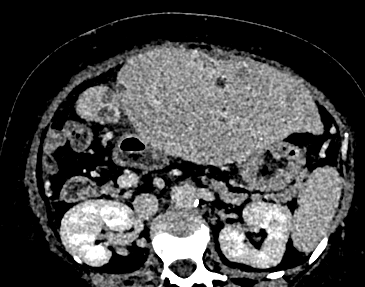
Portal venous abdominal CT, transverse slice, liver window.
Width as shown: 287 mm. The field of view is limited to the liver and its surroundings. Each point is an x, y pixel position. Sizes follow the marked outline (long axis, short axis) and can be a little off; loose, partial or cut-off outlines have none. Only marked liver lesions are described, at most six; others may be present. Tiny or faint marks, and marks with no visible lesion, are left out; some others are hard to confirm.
FINDINGS: At least four marked liver lesions are seen on this slice. (1) Poorly enhancing, hypoattenuating lesion, 1.3 x 1.0 cm, in the liver, at (105, 113). (2) 1.0 x 0.7 cm ovoid hypoattenuating focal lesion in the liver, at (108, 99). (3) Hypoattenuating lesion, in the liver, at (220, 82). This slice passes near its lower end. (4) Hypoattenuating lesion, 0.7 cm, in the liver, at (120, 88). At this size, lesion 4 is too small to characterize. Lesion 1 measures about 45 HU against about 80 HU in the liver around it.
Impression: Multiple liver lesions, up to 1.3 cm here. All are hypoattenuating to the liver.